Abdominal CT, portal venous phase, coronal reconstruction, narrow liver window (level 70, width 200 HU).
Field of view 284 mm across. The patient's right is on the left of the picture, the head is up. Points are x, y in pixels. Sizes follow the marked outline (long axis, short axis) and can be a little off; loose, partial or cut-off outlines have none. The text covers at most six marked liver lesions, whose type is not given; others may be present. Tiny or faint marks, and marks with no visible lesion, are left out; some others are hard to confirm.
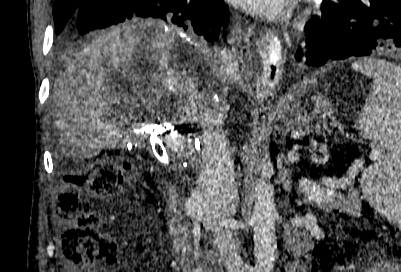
FINDINGS: There is a large hypoattenuating lesion mainly in the right lobe. It is hypoattenuating to the liver parenchyma by about 35 HU (40 versus 75 HU). It enhances only in part, measuring from about 10 to 70 HU. Its outline is notched, as when neighboring lesions touch. Location on the image: (136, 91).
IMPRESSION: Large hypoattenuating lesion mainly in the right lobe on this plane.